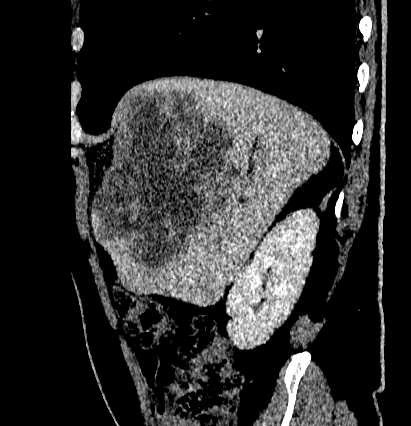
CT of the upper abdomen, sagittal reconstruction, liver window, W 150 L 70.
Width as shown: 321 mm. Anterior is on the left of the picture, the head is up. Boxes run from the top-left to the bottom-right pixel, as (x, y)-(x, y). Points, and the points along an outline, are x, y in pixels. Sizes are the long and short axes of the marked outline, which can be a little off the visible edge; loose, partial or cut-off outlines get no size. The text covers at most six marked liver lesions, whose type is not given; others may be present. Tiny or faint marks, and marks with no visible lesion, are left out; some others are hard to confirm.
A large hypoattenuating lesion is seen mainly in the right lobe. It is hypoattenuating to the liver parenchyma by about 40 HU (40 versus 80 HU). Position: (176, 170).